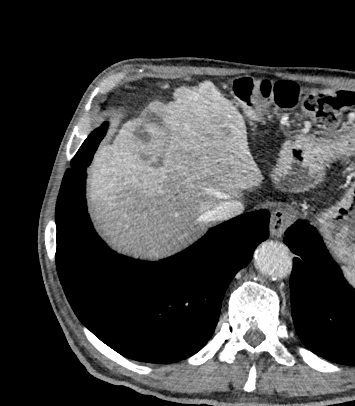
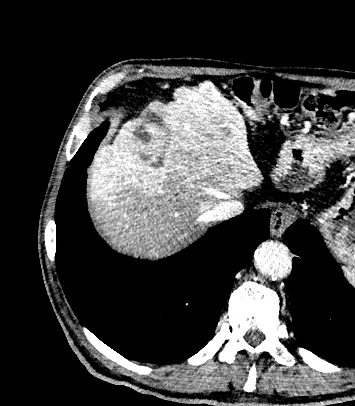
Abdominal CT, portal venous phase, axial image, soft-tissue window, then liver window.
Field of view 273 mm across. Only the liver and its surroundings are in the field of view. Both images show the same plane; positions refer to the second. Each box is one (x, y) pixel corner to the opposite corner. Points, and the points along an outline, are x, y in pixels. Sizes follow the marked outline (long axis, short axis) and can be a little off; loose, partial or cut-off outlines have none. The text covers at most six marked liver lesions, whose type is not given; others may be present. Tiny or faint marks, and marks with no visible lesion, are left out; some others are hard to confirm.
Description: There is a hypoattenuating lesion in the liver, measuring about 4.4 x 2.7 cm. Its attenuation is about 80 HU; the adjacent liver is about 100 HU. It enhances only in part, measuring from about 25 to 115 HU. Its edge follows 147,110 155,110 162,115 164,125 169,134 164,151 163,162 159,166 153,166 140,158 140,144 133,134 133,129 135,125.
Conclusion: Hypoattenuating lesion in the liver, up to 4.4 cm here.